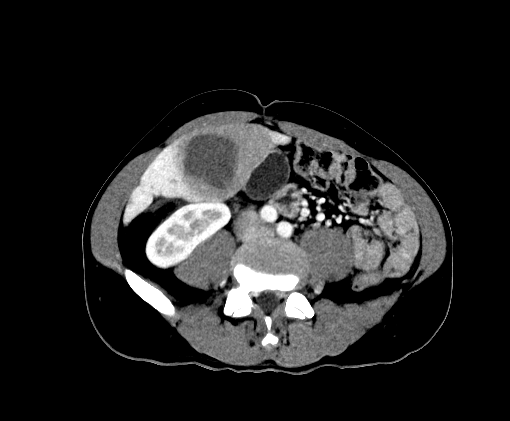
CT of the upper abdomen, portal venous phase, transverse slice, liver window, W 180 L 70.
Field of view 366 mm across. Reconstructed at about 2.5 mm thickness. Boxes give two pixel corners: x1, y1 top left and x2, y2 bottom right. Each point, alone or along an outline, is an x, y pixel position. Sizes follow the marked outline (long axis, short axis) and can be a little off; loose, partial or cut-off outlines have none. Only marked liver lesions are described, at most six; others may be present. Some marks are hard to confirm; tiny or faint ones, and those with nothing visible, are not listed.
This slice shows a large hypoattenuating, poorly enhancing mass in the liver. It measures about 50 HU against about 85 HU in the liver around it. Position: (210, 162).